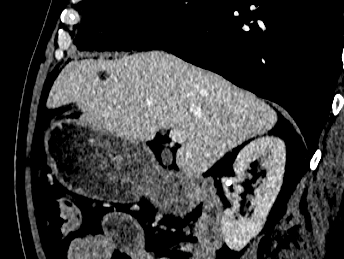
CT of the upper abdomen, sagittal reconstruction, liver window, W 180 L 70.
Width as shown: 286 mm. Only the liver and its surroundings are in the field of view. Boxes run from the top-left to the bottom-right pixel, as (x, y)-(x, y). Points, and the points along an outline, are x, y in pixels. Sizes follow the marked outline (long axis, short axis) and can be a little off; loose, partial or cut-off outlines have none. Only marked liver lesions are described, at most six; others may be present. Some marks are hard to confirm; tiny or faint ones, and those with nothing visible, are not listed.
Findings: This plane shows a round hypoattenuating lesion in the liver, about 10 x 9 mm. Its attenuation is about 5 HU; the adjacent liver is about 90 HU. It is well defined. Its outline runs through (101, 70) (104, 70) (108, 73) (107, 79) (105, 80) (100, 79) (98, 72).
IMPRESSION: Round hypoattenuating lesion in the liver, 1.0 cm on this plane.